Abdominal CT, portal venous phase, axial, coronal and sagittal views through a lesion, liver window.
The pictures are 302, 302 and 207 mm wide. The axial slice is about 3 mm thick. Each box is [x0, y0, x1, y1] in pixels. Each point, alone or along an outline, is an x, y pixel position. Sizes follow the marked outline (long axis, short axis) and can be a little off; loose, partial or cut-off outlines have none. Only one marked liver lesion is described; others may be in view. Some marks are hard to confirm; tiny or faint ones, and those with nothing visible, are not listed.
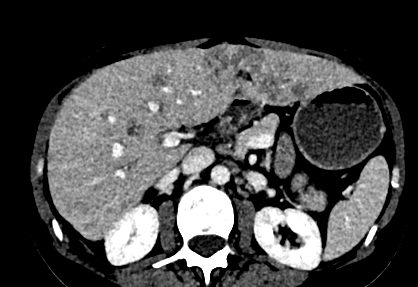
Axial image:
Hypoattenuating mass lesion in the left lobe, abutting the liver capsule. It is hypoattenuating to the liver parenchyma by about 20 HU (80 versus 100 HU). It could be a cluster of lesions or two adjacent lesions that have merged. It lies at (218, 61).
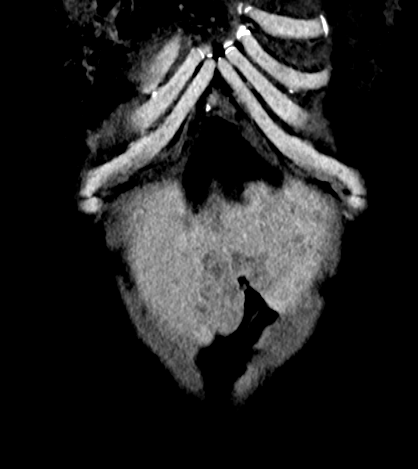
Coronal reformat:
It lies at (220, 270).
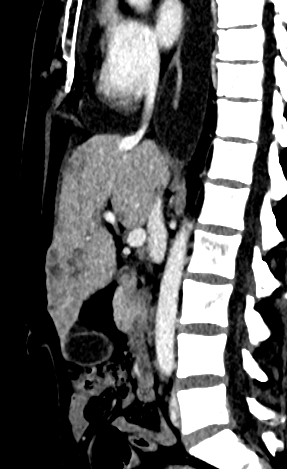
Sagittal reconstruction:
It lies at (63, 269).
Conclusion: Hypoattenuating mass lesion in the left lobe.